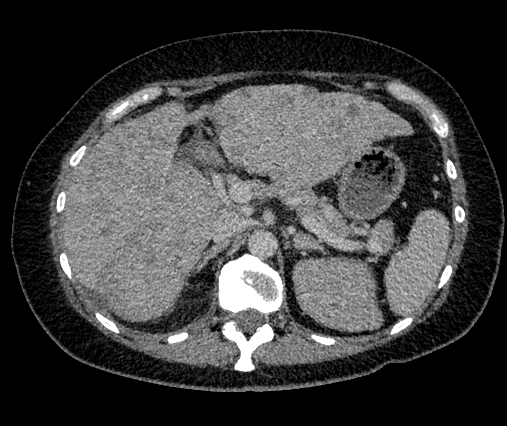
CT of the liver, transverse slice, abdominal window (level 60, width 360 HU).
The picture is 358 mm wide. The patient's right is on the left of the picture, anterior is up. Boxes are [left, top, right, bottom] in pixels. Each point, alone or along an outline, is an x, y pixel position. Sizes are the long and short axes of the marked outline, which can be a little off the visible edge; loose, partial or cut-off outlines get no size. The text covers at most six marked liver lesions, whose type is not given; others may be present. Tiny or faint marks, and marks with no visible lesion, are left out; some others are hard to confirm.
Findings: At least three marked liver lesions are seen on this slice. (1) 9 mm hypoattenuating lesion in the left hepatic lobe, within [347, 104, 358, 116]. (2) Hypoattenuating focal lesion, 7 mm, in the left liver lobe, subcapsular, within [304, 89, 314, 97]. (3) Hypoattenuating focal lesion, 4 mm, in the left liver lobe, within [244, 92, 249, 96]. At this size, lesions 1 and 3 are too small to characterize.
Conclusion: Multiple liver lesions in the left lobe, up to 9 mm here. All are hypoattenuating to the liver.